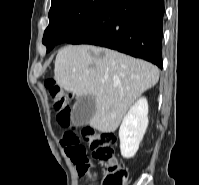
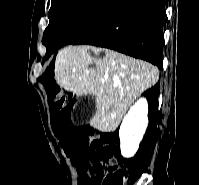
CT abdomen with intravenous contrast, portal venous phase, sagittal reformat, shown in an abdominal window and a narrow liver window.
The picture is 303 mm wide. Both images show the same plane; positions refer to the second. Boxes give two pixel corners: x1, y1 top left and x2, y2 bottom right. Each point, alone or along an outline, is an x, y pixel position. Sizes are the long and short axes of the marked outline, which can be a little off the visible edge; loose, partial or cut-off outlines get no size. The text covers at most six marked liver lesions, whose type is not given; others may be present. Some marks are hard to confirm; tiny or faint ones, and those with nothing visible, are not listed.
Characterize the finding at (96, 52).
Hypoattenuating focal lesion in the right liver lobe, abutting the liver capsule. It measures about 75 HU against about 110 HU in the liver around it. It shows heterogeneous contrast enhancement, from about 40 to 110 HU.
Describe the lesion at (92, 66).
Hypoattenuating lesion in the right hepatic lobe, about 14 x 11 mm. It is hypoattenuating to the liver parenchyma by about 40 HU (70 versus 110 HU).